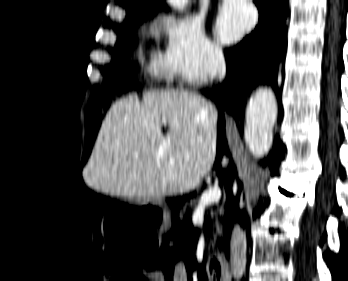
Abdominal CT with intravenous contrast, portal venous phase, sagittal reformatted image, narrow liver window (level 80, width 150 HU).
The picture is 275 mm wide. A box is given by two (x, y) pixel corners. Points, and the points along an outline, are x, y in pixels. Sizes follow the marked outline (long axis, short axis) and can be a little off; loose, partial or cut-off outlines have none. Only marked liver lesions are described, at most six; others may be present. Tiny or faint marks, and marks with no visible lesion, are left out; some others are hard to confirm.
This plane shows two marked liver lesions. (1) Hypoattenuating lesion, 10 x 6 mm, in the liver, outline (163, 123) (167, 123) (168, 126) (168, 132) (166, 132) (165, 135) (161, 129). (2) Hypoattenuating lesion in the liver, at (140, 93). Lesion 1 is hypoattenuating to the liver parenchyma by about 75 HU (35 versus 110 HU). It is well circumscribed.